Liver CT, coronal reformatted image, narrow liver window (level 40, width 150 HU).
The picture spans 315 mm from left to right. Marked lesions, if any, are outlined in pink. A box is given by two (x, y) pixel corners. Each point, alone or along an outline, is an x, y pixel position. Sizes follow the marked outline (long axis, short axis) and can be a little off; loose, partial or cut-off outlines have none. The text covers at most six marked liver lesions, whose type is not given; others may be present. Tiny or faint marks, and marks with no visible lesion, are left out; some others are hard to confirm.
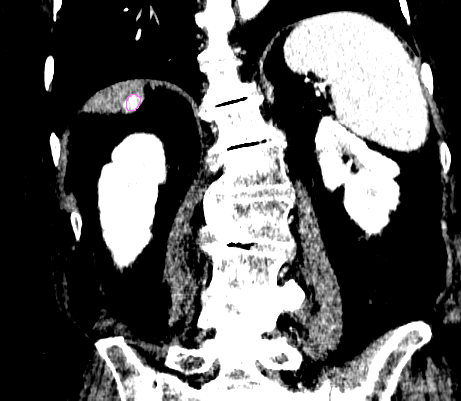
Description: This plane shows a hyperattenuating focal lesion in the right hepatic lobe, subcapsular, about 1.1 x 0.8 cm. Its attenuation is about 120 HU; the adjacent liver is about 50 HU.
Impression: Hyperattenuating focal lesion in the right hepatic lobe, up to 1.1 cm here.